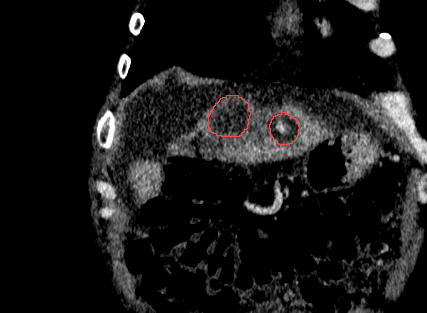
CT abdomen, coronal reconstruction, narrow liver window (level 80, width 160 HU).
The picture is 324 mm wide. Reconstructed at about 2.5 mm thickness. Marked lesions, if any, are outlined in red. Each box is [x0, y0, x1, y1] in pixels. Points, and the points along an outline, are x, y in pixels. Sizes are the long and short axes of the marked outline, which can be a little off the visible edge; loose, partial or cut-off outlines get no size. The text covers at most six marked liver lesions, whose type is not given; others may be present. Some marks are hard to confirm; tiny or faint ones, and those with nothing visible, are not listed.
This plane shows two marked liver lesions. (1) Round hypoattenuating lesion, 34 x 29 mm, in the left liver lobe, at (230, 116). (2) 24 x 21 mm rounded heterogeneous lesion in the left lobe, at (284, 129). Lesion 1's attenuation is about 30 HU; the adjacent liver is about 60 HU.